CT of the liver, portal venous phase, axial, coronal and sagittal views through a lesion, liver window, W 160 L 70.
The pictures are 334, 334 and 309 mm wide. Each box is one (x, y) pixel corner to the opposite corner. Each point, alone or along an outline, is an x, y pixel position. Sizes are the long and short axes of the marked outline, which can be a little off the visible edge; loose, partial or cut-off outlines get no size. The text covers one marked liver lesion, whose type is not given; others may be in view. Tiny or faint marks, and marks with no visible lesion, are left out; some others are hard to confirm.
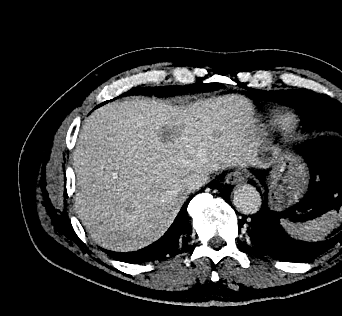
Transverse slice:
There is a hypoattenuating lesion in the left liver lobe, measuring about 20 x 16 mm. It measures about 45 HU against about 75 HU in the liver around it. Outline: 262,144 266,145 272,151 272,158 267,163 263,163 257,156 258,147.
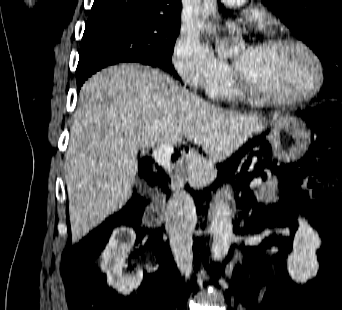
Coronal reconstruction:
It lies at (265, 116).
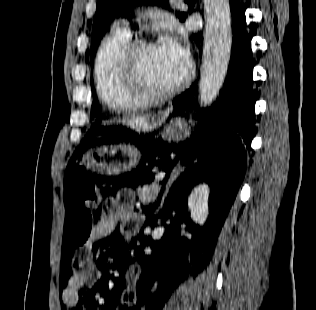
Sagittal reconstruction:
Location on the image: (153, 116).
Summary: Hypoattenuating lesion in the left liver lobe.